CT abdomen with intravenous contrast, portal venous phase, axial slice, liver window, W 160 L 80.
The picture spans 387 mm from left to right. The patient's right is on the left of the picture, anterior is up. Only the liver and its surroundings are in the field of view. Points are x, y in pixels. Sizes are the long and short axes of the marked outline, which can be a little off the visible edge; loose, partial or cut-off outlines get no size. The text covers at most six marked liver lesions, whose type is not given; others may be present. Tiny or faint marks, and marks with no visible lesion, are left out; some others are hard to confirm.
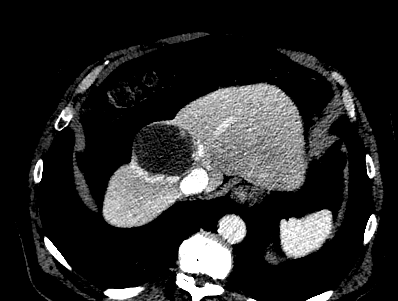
Description: A round hypoattenuating focal lesion is seen in the liver, abutting the liver capsule; it measures about 62 x 53 mm on this slice. Its attenuation is about 20 HU; the adjacent liver is about 105 HU. It is well defined.
Conclusion: Round hypoattenuating focal lesion, 6.2 cm, in the liver.